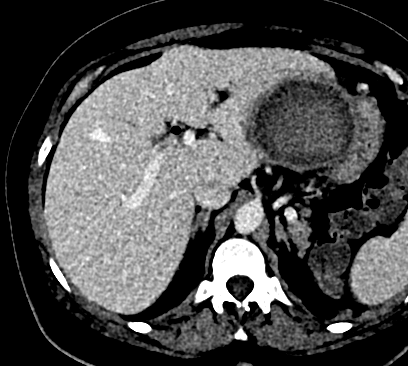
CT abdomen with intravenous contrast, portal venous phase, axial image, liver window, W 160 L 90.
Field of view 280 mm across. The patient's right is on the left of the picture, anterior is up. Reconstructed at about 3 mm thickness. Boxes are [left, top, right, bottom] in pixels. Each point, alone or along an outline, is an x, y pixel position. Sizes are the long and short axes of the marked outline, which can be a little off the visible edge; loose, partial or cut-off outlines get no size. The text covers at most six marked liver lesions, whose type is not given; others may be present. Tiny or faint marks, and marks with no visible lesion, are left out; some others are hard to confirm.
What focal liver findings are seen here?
Hypoattenuating, poorly enhancing lesion mostly in the left hepatic lobe, about 77 x 64 mm.
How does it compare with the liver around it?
It is hypoattenuating to the liver parenchyma by about 50 HU (55 versus 105 HU).
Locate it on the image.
Its bounding box is [244, 73, 354, 165].